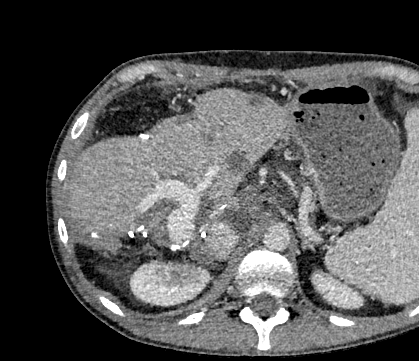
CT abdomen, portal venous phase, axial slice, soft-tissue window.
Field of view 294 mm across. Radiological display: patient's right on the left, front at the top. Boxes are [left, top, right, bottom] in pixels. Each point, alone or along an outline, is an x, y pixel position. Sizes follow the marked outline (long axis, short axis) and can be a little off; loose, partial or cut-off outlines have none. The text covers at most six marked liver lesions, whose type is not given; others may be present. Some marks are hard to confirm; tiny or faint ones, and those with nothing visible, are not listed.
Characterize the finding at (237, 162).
Rounded hypoattenuating, poorly enhancing lesion in the liver, about 1.6 x 1.6 cm. It is hypoattenuating to the liver parenchyma by about 65 HU (35 versus 100 HU).
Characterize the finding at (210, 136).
Rounded poorly enhancing, hypoattenuating focal lesion in the liver. It is larger on the slices below. It measures about 60 HU against about 95 HU in the liver around it.
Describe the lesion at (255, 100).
Hypoattenuating lesion in the left hepatic lobe, subcapsular, about 1.0 x 0.8 cm. It is hypoattenuating to the liver parenchyma by about 55 HU (35 versus 90 HU).